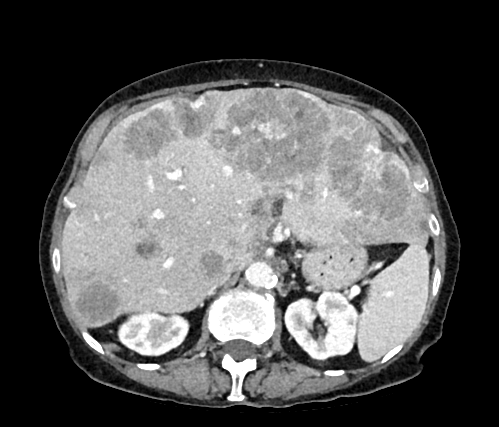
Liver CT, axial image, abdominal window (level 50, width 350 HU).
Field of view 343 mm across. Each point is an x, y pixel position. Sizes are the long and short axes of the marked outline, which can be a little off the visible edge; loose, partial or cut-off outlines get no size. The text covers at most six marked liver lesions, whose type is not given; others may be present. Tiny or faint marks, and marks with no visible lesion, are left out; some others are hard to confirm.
There are eight marked areas on this slice; they are parts of two liver lesions. (1a) Large lobulated hypoattenuating part, mostly in the left hepatic lobe, at (278, 136). (1b) Hypoattenuating part, 7.2 x 3.0 cm, in the liver, at (144, 138). (2) Round hypoattenuating mass, 3.4 x 2.9 cm, in the right hepatic lobe, toward the back, at (96, 302). (1c) Hypoattenuating part, 1.8 x 1.5 cm, in the liver, at (210, 262). (1d) Round hypoattenuating part, 1.8 x 1.5 cm, in the right lobe, at (148, 247). (1e) 1.5 x 1.0 cm hypoattenuating part in the left liver lobe, at (307, 194). Part 1a's attenuation is about 100 HU; the adjacent liver is about 140 HU. It is heterogeneous, ranging from about 75 to 145 HU. It could be a cluster of lesions or two adjacent lesions that have merged.